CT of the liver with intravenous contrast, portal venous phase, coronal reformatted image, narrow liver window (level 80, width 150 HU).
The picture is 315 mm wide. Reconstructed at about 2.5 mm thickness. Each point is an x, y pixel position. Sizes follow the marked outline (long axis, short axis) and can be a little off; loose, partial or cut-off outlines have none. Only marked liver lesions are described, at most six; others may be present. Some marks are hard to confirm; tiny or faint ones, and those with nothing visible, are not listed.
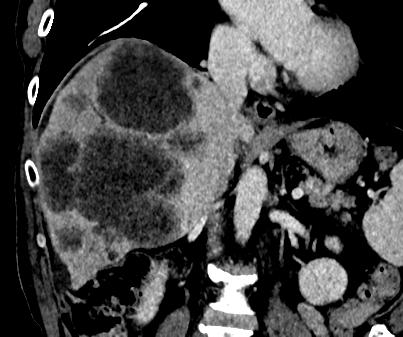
- Findings: There are four marked areas on this plane; they are parts of two liver lesions. (1a) Large lobulated hypoattenuating part in the right lobe, at (122, 181). (1b) Poorly enhancing, hypoattenuating part, 19 x 16 mm, in the right liver lobe, at (71, 238). (1c) 16 x 12 mm ovoid hypoattenuating part in the right liver lobe, at (78, 102). (2) 8 mm hypoattenuating lesion in the right hepatic lobe, at (112, 255). Lesion 2 is too small to characterize.
- Appearance: Part 1a is hypoattenuating to the liver parenchyma by about 55 HU (30 versus 85 HU). It may consist of adjoining lesions.
- Impression: Multiple liver lesions in the right lobe. All are hypoattenuating to the liver.